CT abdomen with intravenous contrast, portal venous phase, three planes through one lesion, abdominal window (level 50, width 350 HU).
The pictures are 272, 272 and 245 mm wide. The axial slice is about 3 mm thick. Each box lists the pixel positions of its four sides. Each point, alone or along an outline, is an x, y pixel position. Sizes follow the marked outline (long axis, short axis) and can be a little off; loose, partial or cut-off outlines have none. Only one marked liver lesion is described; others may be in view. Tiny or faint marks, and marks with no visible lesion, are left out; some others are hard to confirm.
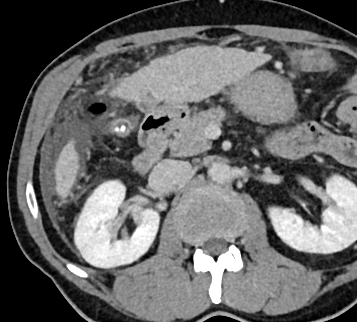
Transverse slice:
There is an oval hypoattenuating lesion in the liver, measuring about 13 x 10 mm. Its attenuation is about 85 HU; the adjacent liver is about 110 HU. Its outline runs through (147, 92) (150, 92) (154, 99) (152, 104) (149, 107) (145, 108) (140, 105) (140, 102) (141, 97).
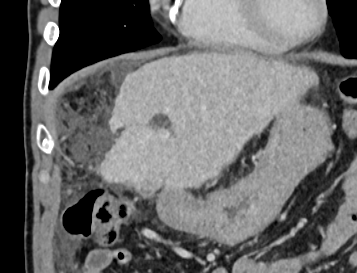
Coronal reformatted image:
Position: (147, 186).
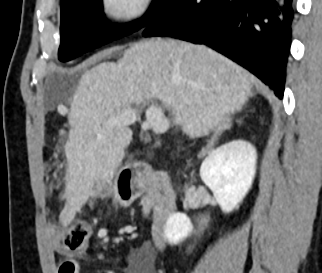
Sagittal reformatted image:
13 x 11 mm. Outline: (96, 180) (102, 180) (106, 182) (108, 186) (106, 192) (98, 193) (92, 188) (92, 185).
IMPRESSION: Oval hypoattenuating lesion in the liver.